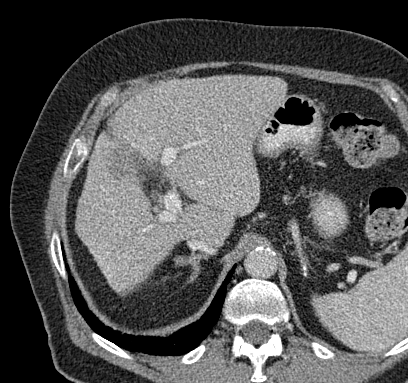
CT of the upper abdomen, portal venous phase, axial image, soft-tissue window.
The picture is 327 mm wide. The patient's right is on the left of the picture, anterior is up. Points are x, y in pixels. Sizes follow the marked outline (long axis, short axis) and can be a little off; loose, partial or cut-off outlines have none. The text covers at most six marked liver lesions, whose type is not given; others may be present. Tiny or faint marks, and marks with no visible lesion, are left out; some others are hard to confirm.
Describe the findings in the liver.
There is a rounded poorly enhancing, hypoattenuating lesion in the right lobe, measuring about 2.8 x 2.5 cm.
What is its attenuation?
It is hypoattenuating to the liver parenchyma by about 40 HU (55 versus 95 HU).